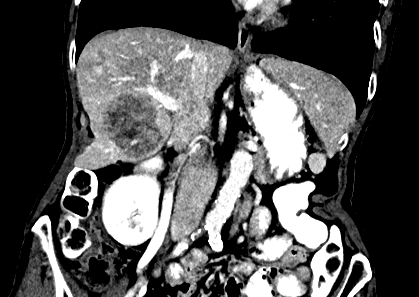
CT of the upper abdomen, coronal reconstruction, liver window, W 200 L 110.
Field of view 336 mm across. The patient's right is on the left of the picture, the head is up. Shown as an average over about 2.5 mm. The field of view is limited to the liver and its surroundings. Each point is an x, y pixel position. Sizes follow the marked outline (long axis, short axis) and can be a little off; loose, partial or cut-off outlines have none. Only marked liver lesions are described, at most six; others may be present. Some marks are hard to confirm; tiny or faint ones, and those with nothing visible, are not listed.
Findings: Hypoattenuating lesion in the right lobe. It measures about 90 HU against about 140 HU in the liver around it. Its attenuation is heterogeneous, from about 55 to 120 HU. Position: (131, 118).
Impression: Hypoattenuating lesion in the right lobe.